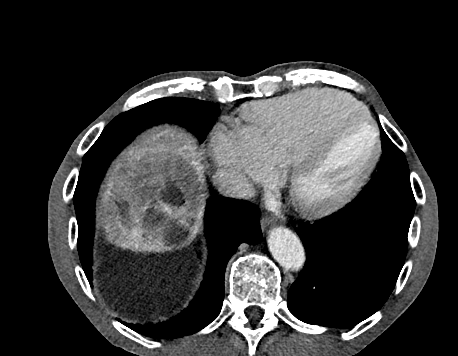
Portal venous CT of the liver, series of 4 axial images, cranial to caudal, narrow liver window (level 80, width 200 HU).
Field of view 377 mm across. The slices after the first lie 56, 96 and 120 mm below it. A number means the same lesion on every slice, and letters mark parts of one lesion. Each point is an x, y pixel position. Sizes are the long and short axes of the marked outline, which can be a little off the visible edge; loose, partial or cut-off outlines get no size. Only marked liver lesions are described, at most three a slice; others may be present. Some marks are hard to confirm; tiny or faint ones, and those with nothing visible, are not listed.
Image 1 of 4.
(1) This slice shows a round faintly hypoattenuating lesion mainly in the right lobe, about 93 by 80 mm. Its attenuation is about 65 HU; the adjacent liver is about 80 HU. It is partially enhancing, ranging from about 25 to 100 HU.
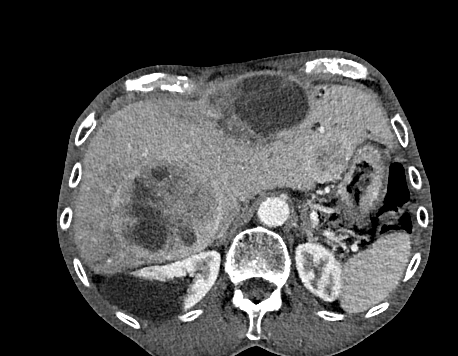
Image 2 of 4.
Three focal liver lesions are marked on this slice. (1) 84 by 76 mm round hypoattenuating lesion mostly in the right hepatic lobe, at (165, 210). (2) Large hypoattenuating, poorly enhancing mass lesion in the left lobe, at (256, 110). This slice passes near its upper end. (3) Faintly hypoattenuating focal lesion, in the left liver lobe, at (333, 155). Lesion 1 measures about 65 HU against about 95 HU in the liver around it. It is partially enhancing, ranging from about 25 to 90 HU.
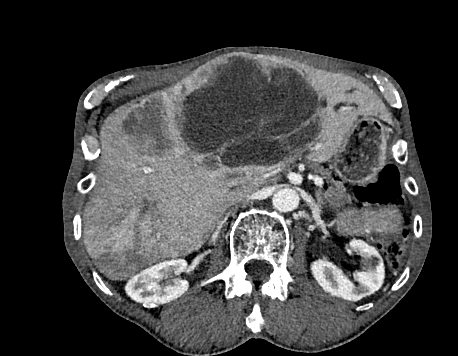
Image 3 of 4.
This slice shows three marked areas, which belong to two liver lesions. (2a) 119 by 92 mm hypoattenuating part mostly in the left hepatic lobe, at (252, 111). (2b) 49 by 44 mm rounded poorly enhancing, hypoattenuating part mainly in the right lobe, at (146, 126). (4) Hypoattenuating lesion, in the right liver lobe, at (132, 259). Part 2a is hypoattenuating to the liver parenchyma by about 65 HU (30 versus 95 HU).
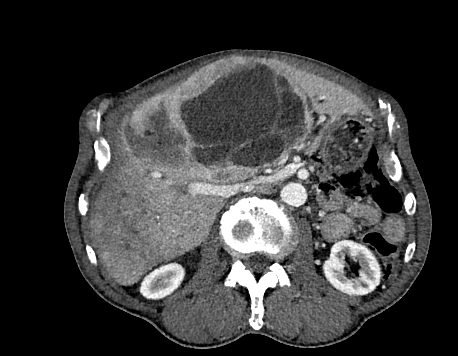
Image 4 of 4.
One marked liver lesion appears as two separate parts on this slice. (2a) Round hypoattenuating part, 104 by 89 mm, mainly in the left lobe, at (248, 117). (2b) Hypoattenuating, poorly enhancing part, mostly in the right hepatic lobe, at (154, 140). Part 2a measures about 30 HU against about 90 HU in the liver around it. It is well defined.
IMPRESSION: These slices show four marked liver lesions in both lobes.